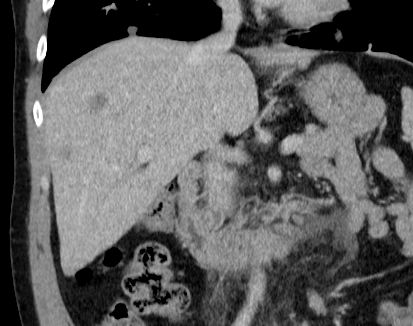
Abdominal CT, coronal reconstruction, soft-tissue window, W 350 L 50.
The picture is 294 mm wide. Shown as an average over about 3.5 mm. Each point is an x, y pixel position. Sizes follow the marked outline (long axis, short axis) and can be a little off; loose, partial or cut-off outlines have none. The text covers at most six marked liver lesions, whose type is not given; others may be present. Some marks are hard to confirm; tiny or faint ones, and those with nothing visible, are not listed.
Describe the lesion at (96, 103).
Hypoattenuating lesion in the right lobe, about 1.6 x 1.3 cm. It is hypoattenuating to the liver parenchyma by about 40 HU (60 versus 100 HU).
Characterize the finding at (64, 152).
Rounded hypoattenuating lesion in the right hepatic lobe, about 1.4 x 1.1 cm. Its attenuation is about 75 HU; the adjacent liver is about 100 HU.